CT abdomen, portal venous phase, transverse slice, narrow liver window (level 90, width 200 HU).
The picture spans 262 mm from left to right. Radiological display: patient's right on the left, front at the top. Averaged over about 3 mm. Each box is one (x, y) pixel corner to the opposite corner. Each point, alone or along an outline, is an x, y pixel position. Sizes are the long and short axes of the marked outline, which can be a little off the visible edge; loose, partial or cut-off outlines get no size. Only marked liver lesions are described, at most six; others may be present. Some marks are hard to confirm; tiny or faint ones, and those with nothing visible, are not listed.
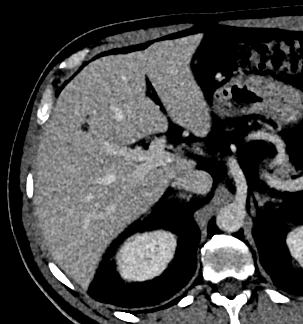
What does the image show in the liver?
Hypoattenuating lesion in the right liver lobe, about 0.8 cm. It is too small to characterize.
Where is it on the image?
It lies within (80, 123) to (89, 131).